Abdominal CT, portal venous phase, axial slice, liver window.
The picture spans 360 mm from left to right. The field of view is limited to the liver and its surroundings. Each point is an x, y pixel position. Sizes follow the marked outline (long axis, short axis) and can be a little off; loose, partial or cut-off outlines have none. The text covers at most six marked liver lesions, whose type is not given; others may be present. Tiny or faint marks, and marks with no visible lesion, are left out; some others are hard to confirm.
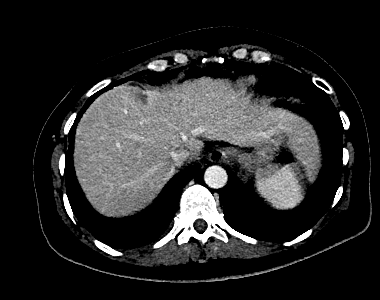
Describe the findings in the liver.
A hypoattenuating focal lesion is seen in the liver; it measures about 15 x 12 mm on this slice.
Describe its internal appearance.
It measures about 70 HU against about 105 HU in the liver around it.